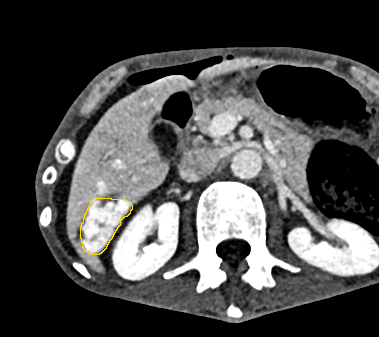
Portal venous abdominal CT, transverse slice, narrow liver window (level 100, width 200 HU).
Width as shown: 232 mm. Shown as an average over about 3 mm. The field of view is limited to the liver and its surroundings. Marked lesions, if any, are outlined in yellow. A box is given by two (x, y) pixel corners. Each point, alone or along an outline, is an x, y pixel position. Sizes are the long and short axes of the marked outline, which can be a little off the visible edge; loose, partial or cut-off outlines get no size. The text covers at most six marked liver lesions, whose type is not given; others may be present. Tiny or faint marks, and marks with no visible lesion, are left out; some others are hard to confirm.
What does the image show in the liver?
Ovoid hyperattenuating mass in the right hepatic lobe, toward the back, about 39 by 22 mm.
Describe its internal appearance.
It measures about 180 HU against about 125 HU in the liver around it. It shows heterogeneous contrast enhancement, from about 130 to 205 HU.